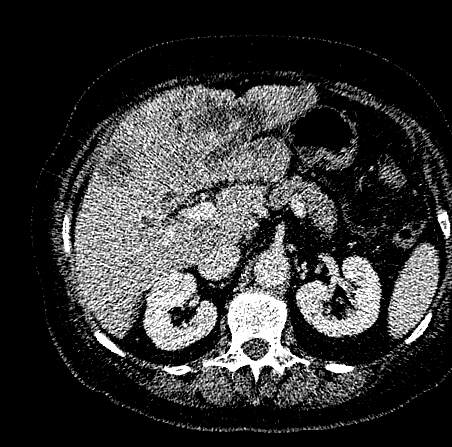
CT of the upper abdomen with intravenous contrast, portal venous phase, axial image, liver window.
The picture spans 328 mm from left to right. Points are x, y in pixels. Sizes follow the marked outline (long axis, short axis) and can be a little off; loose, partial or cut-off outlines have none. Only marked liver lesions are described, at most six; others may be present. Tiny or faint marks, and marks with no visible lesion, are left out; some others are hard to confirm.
There are at least three marked areas on this slice; they are parts of at least two liver lesions. (1a) Large poorly enhancing, hypoattenuating part, mainly in the left lobe, at (228, 128). (1b) 29 x 25 mm round poorly enhancing, hypoattenuating part in the right liver lobe, at (115, 168). (2) Hypoattenuating lesion in the liver, at (171, 195). It is larger on the slices below. Part 1a is hypoattenuating to the liver parenchyma by about 30 HU (50 versus 80 HU).